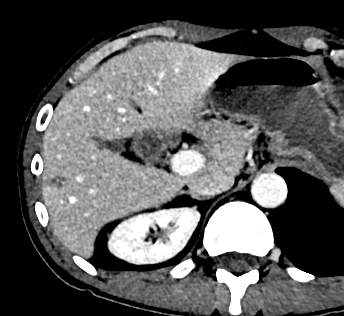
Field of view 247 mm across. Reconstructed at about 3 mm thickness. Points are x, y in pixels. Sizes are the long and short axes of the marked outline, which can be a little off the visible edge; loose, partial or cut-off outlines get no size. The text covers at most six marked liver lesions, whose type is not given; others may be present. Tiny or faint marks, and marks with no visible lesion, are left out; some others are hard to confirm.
Portal venous abdominal CT, axial image, liver window, W 200 L 90.
Findings: A hypoattenuating lesion is seen in the right liver lobe; it measures about 12 x 9 mm on this slice. It measures about 75 HU against about 115 HU in the liver around it. It lies at (58, 181).
Impression: Hypoattenuating lesion in the right liver lobe, 1.2 cm on this slice.